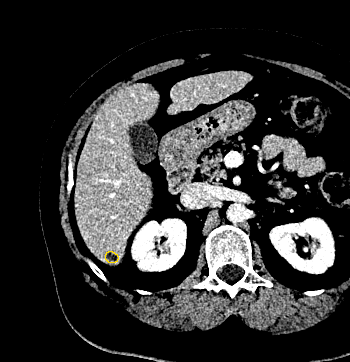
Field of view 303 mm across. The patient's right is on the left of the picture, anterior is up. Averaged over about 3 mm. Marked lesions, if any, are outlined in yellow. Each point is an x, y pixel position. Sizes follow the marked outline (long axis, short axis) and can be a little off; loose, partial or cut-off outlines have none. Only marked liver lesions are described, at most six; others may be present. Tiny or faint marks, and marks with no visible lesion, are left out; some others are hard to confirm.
Portal venous abdominal CT, axial slice, liver window.
- Findings: A hypoattenuating lesion is seen in the right hepatic lobe, toward the back; it measures about 10 x 8 mm on this slice.
- Appearance: It measures about 15 HU against about 80 HU in the liver around it.
- Impression: Hypoattenuating lesion in the right hepatic lobe, 1.0 cm on this slice.